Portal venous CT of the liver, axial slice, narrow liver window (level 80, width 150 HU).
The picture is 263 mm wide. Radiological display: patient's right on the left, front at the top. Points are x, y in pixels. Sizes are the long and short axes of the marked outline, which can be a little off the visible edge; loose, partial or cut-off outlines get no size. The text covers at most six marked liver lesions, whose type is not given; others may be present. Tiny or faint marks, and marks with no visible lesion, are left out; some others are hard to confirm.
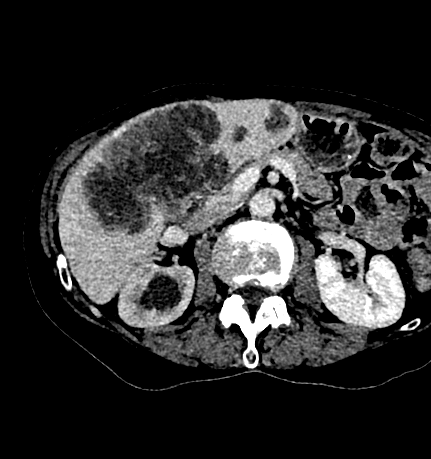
Description: Three marked liver lesions are seen on this slice. (1) Hypoattenuating mass, 98 x 67 mm, mainly in the right lobe, at (165, 161). (2) 18 x 16 mm rounded poorly enhancing, hypoattenuating focal lesion in the left liver lobe, at (277, 120). (3) Hypoattenuating lesion, 10 x 7 mm, in the left hepatic lobe, at (239, 134). Lesion 1 is hypoattenuating to the liver parenchyma by about 60 HU (40 versus 100 HU). It is partially enhancing, ranging from about 15 to 70 HU.
Conclusion: Multiple liver lesions in both lobes, up to 9.8 cm here. All are hypoattenuating to the liver.